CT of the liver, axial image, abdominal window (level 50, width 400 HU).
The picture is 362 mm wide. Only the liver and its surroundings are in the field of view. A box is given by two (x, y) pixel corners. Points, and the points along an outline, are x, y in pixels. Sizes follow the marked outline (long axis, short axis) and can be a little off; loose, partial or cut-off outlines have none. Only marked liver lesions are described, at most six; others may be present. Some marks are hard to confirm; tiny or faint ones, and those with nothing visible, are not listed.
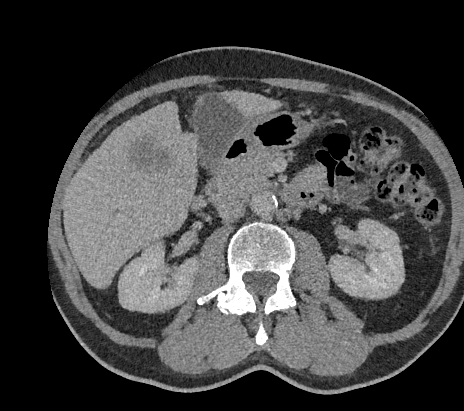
Description: Hypoattenuating lesion mainly in the right lobe. It is larger on the slices above. It is hypoattenuating to the liver parenchyma by about 35 HU (45 versus 80 HU). It lies at (145, 153).
IMPRESSION: Hypoattenuating lesion mainly in the right lobe.